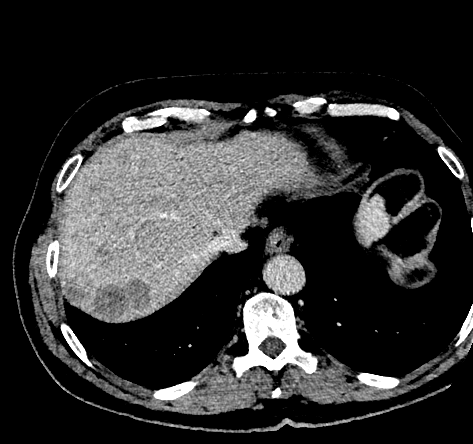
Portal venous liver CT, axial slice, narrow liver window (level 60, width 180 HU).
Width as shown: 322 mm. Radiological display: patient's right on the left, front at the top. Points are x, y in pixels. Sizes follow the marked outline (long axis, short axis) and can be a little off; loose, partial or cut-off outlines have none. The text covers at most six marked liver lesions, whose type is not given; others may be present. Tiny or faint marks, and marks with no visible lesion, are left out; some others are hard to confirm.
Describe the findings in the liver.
Large hypoattenuating lesion in the right liver lobe, toward the back.
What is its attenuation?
It measures about 60 HU against about 85 HU in the liver around it. It may consist of adjoining lesions.
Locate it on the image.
Position: (113, 301).